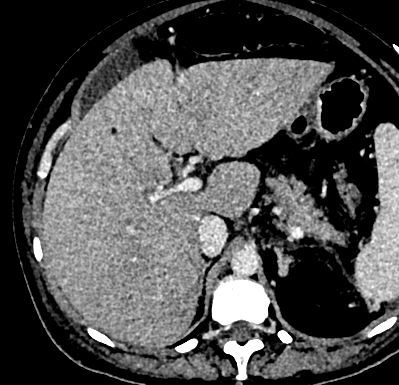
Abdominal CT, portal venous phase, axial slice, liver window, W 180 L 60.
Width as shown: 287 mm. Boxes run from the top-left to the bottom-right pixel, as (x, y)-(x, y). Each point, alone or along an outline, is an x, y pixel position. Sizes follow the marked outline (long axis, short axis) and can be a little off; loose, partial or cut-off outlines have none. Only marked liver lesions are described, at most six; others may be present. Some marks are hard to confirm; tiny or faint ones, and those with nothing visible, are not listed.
There is a hypoattenuating lesion in the right liver lobe, anteriorly, measuring about 0.5 cm. At this size it is too small to characterize. It lies within (111, 128)-(116, 133).